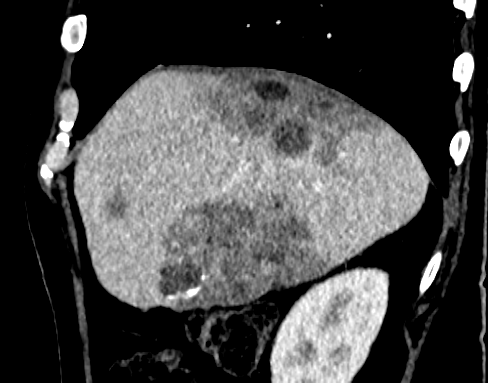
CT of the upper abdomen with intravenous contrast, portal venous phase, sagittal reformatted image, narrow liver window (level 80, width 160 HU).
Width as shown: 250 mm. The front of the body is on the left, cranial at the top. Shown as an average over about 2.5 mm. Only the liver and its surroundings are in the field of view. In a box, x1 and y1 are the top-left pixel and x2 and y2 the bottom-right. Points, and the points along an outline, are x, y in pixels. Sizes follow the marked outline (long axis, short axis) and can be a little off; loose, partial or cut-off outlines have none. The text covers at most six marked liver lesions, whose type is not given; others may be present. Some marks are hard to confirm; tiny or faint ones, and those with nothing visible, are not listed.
Description: There are four marked areas on this plane; they are parts of three liver lesions. (1) Hypoattenuating lesion, 87 x 55 mm, in the right liver lobe, within x1=159 y1=195 x2=328 y2=310. (2a) 84 x 41 mm hypoattenuating part in the right hepatic lobe, within x1=204 y1=68 x2=365 y2=155. (3) Hypoattenuating lesion, 14 x 13 mm, in the right lobe, toward the front, within x1=104 y1=191 x2=129 y2=218. (2b) Hypoattenuating part, in the right liver lobe, toward the back, at (327, 154). Lesion 1's attenuation is about 70 HU; the adjacent liver is about 105 HU. It enhances unevenly, from about 45 to 95 HU.
IMPRESSION: Multiple liver lesions in the right lobe, up to 8.7 cm here. All are hypoattenuating to the liver.